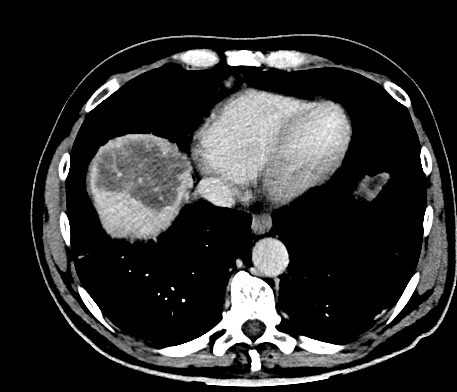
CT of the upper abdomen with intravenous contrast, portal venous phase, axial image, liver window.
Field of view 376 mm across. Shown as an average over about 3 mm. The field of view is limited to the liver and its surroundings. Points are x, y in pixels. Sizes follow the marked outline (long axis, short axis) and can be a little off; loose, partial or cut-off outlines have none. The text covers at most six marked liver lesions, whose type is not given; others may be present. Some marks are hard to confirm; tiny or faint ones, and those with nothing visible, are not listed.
On this image: There is a large hypoattenuating, poorly enhancing mass mostly in the right hepatic lobe. This slice passes near its upper end. It measures about 50 HU against about 90 HU in the liver around it. It lies at (141, 167).
IMPRESSION: Large hypoattenuating, poorly enhancing mass mostly in the right hepatic lobe on this slice.